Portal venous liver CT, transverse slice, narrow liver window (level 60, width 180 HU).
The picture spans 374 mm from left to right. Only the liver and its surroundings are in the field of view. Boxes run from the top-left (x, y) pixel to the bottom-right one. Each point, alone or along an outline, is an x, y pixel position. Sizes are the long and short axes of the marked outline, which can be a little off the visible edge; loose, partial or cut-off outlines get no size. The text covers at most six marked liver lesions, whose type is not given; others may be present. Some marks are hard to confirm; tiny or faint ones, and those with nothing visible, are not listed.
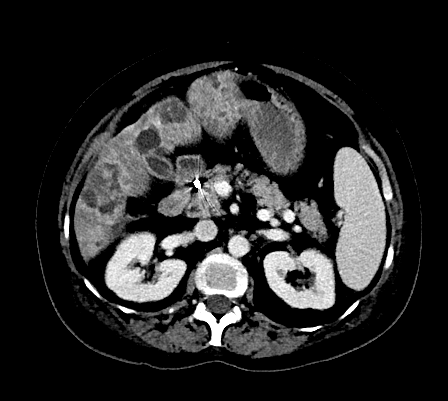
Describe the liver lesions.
There are at least four marked areas on this slice; they are parts of at least two liver lesions. (1) Large hypoattenuating mass lesion in the right hepatic lobe, subcapsular, at (104, 193). (2a) Hypoattenuating part in the liver, at (148, 141). It is larger on the slices above. (2b) Hypoattenuating part, mainly in the left lobe, at (172, 111). It is larger on the slices above. (2c) Hypoattenuating part, in the left lobe, at (216, 126). It is larger on the slices above.
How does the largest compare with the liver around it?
Lesion 1's attenuation is about 45 HU; the adjacent liver is about 65 HU. It is partially enhancing, ranging from about 15 to 70 HU.